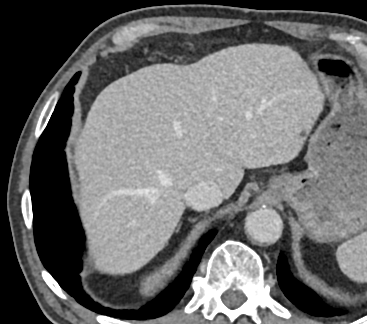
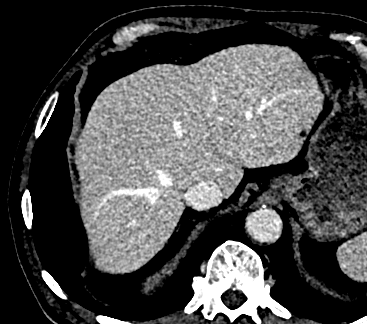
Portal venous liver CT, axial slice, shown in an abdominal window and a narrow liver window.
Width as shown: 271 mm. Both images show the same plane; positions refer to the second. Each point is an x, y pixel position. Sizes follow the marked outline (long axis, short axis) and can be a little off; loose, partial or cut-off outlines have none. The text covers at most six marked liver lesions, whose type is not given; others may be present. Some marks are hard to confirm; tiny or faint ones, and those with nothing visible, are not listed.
- Findings: A hypoattenuating lesion is seen in the left liver lobe. It is larger on the slices above.
- Position: (303, 133).
- Impression: Hypoattenuating lesion in the left liver lobe.